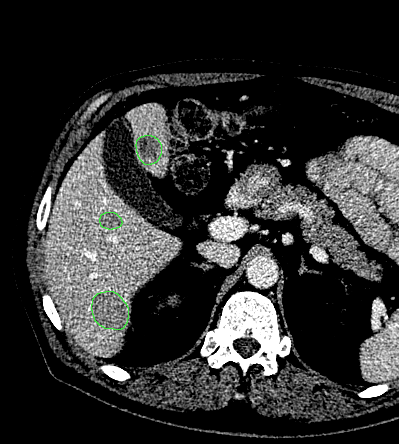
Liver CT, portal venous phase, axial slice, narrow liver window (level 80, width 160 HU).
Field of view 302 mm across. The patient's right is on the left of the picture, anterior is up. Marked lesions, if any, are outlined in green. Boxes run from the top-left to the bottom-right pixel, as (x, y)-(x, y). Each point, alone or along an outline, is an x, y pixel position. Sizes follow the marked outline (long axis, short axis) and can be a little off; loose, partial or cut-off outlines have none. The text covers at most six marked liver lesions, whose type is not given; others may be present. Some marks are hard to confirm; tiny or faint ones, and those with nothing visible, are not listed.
Description: Three focal liver lesions are marked on this slice. (1) Hypoattenuating lesion, 31 x 25 mm, in the right liver lobe, at (109, 310). (2) Rounded hypoattenuating focal lesion, 21 x 19 mm, in the liver, at (149, 149). (3) Hypoattenuating lesion, 16 x 12 mm, in the right lobe, at (109, 220). Lesion 1 is hypoattenuating to the liver parenchyma by about 20 HU (75 versus 95 HU).
Impression: Multiple liver lesions, up to 3.1 cm here. All are hypoattenuating to the liver.